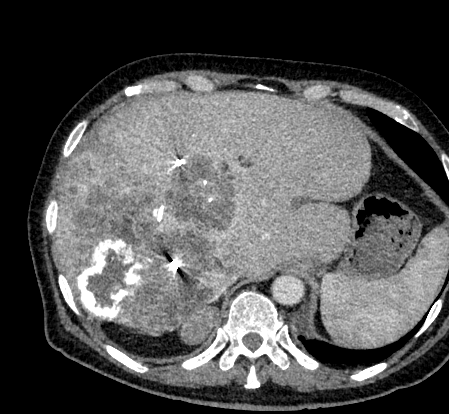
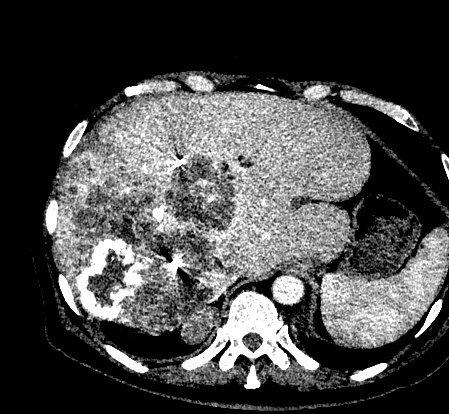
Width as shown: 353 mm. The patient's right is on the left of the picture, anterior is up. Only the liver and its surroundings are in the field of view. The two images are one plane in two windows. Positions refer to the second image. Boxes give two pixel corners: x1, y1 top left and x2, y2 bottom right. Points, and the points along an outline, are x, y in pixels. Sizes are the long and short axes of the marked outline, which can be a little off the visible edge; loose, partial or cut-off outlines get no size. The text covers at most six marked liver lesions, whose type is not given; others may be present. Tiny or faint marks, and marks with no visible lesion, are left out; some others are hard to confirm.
Portal venous abdominal CT, transverse slice, soft-tissue window, then liver window.
Description: A large lobulated heterogeneous lesion is seen mostly in the right hepatic lobe. It may consist of adjoining lesions. A markedly hyperattenuating focus of over 300 HU lies within it at (87, 297). Location on the image: (142, 263).
Conclusion: Large lobulated heterogeneous lesion mostly in the right hepatic lobe.